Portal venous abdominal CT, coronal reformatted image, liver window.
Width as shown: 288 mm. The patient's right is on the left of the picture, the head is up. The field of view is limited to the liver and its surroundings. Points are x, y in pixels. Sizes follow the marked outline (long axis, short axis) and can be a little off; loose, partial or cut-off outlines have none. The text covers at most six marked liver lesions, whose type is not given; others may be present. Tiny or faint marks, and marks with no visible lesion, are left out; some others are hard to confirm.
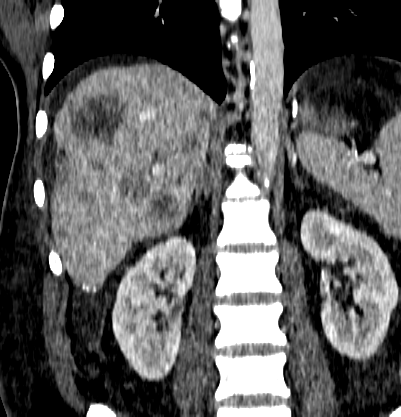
Findings: This plane shows at least six marked areas, which belong to at least five liver lesions. (1a) Rounded poorly enhancing, hypoattenuating part, 44 by 42 mm, in the right lobe, at (96, 119). (2) Lobulated hypoattenuating mass lesion in the right lobe, 51 by 22 mm overall, at (163, 206). (3) 14 by 12 mm hypoattenuating lesion in the liver, at (190, 143). (1b) Hypoattenuating, poorly enhancing part, 13 by 10 mm, in the right liver lobe, at (63, 159). (4) Hypoattenuating lesion in the right lobe, at (86, 198). Only its margin lies in this plane. (5) Hypoattenuating focal lesion in the right hepatic lobe, at (60, 234). Part 1a's attenuation is about 50 HU; the adjacent liver is about 105 HU.
Summary: Multiple liver lesions, up to 5.1 cm here. All are hypoattenuating to the liver.